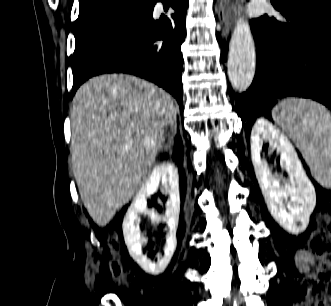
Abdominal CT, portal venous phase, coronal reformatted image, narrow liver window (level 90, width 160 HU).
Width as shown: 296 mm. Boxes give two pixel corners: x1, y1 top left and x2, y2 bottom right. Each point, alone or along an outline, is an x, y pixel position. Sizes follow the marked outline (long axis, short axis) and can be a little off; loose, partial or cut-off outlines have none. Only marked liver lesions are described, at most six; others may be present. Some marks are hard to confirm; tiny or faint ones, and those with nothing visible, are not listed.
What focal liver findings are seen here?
There is a hypoattenuating, poorly enhancing focal lesion in the liver, subcapsular.
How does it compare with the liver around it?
It is hypoattenuating to the liver parenchyma by about 45 HU (50 versus 95 HU).
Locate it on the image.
It lies at (169, 130).